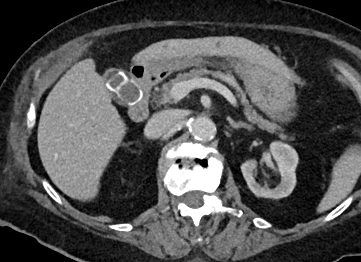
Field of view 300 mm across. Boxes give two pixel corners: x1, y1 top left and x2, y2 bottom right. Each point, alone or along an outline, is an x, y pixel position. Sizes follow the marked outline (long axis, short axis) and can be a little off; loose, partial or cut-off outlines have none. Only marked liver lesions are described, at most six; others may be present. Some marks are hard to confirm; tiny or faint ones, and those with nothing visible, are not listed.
Liver CT, portal venous phase, transverse slice, soft-tissue window.
{"findings": "A hypoattenuating lesion is seen in the left hepatic lobe; it measures about 0.4 cm on this slice. At this size it is too small to characterize.", "position": "Its bounding box is x1=216 y1=42 x2=219 y2=46.", "impression": "Hypoattenuating lesion, 4 mm, in the left hepatic lobe."}